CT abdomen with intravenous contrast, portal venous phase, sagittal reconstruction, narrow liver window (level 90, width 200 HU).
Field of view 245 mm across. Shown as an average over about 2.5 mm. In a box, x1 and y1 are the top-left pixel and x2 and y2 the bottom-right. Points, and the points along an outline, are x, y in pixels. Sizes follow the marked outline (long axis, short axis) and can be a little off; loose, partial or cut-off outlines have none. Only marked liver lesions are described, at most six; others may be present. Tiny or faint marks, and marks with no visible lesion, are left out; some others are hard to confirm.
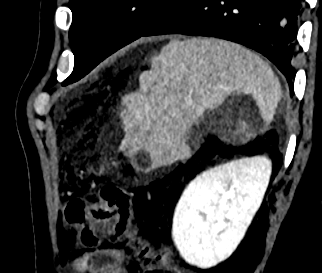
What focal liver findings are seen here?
This plane shows two marked liver lesions. (1) Hypoattenuating lesion in the right lobe, toward the back, subcapsular, at (237, 119). (2) 1.5 x 1.3 cm rounded hypoattenuating lesion in the right lobe, within x1=133 y1=150 x2=150 y2=167.
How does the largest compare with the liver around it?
Lesion 1 is hypoattenuating to the liver parenchyma by about 70 HU (45 versus 115 HU). It is partially enhancing, ranging from about 15 to 75 HU. It is well defined.